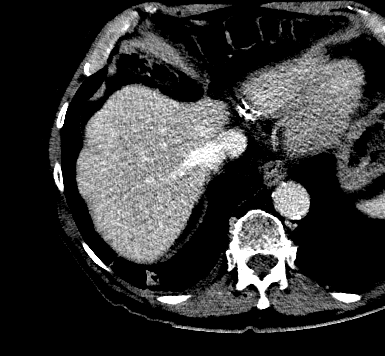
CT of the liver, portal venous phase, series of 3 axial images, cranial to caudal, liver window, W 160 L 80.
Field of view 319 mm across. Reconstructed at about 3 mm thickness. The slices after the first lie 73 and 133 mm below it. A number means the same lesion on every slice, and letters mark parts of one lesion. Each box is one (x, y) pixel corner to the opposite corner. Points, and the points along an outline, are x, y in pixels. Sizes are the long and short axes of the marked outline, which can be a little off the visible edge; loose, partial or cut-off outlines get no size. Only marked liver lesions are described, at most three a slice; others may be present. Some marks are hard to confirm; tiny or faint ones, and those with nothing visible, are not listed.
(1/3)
No marked lesion here.
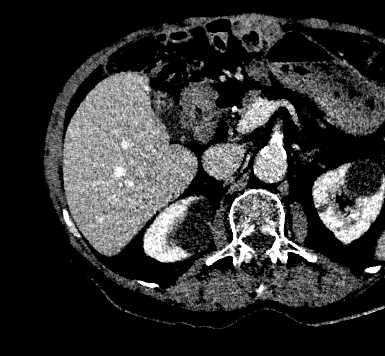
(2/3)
No marked lesion here.
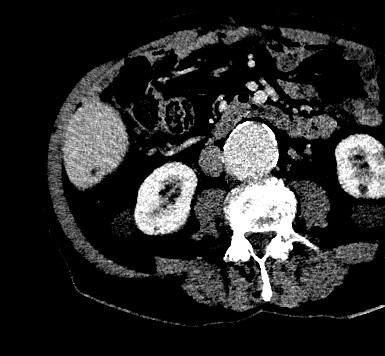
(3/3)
(1) This slice shows a hypoattenuating lesion in the right liver lobe, about 7 mm. It is too small to characterize. It lies within (90, 168) to (97, 175).
Impression: One marked liver lesion is seen on these slices in the right lobe.